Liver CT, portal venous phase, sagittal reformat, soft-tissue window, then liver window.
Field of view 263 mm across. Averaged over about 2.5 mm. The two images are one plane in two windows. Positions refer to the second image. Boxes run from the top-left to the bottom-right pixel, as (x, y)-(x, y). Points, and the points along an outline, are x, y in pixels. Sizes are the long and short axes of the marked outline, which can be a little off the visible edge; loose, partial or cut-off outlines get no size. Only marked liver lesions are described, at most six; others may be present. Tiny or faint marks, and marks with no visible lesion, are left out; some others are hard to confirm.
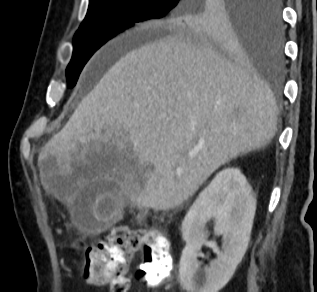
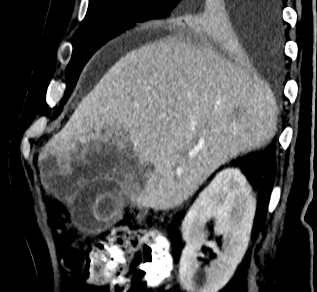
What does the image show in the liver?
A large poorly enhancing, hypoattenuating lesion is seen in the liver.
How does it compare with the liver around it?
Its attenuation is about 45 HU; the adjacent liver is about 90 HU. It could be a cluster of lesions or two adjacent lesions that have merged.
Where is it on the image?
It lies at (109, 160).